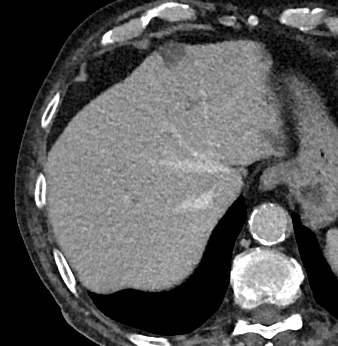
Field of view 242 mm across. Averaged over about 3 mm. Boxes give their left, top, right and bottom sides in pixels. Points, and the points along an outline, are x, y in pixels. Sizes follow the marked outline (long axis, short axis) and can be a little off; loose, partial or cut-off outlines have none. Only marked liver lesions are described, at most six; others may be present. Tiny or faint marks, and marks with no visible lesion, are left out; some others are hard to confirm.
Abdominal CT with intravenous contrast, portal venous phase, axial image, soft-tissue window, W 360 L 60.
This slice shows a hypoattenuating focal lesion in the liver, about 2.1 x 1.9 cm. It measures about 10 HU against about 80 HU in the liver around it. It is well circumscribed. Its outline runs through (165, 43) (182, 43) (184, 46) (185, 55) (173, 69) (169, 69) (162, 64) (162, 56) (158, 53) (158, 47).